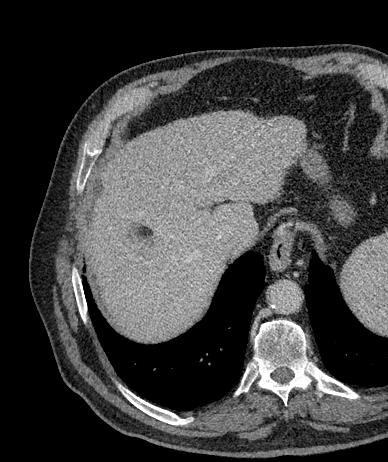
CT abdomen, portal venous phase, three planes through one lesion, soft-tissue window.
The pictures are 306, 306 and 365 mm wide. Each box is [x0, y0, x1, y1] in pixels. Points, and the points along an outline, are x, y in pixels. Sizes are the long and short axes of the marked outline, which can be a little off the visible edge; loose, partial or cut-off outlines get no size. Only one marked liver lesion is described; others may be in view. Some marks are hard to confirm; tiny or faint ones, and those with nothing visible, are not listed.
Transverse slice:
This slice shows a hypoattenuating lesion in the right lobe, about 2.2 x 1.8 cm. Its attenuation is about 40 HU; the adjacent liver is about 90 HU. It is heterogeneous, ranging from about -40 to 85 HU. Position: [127, 226, 152, 248].
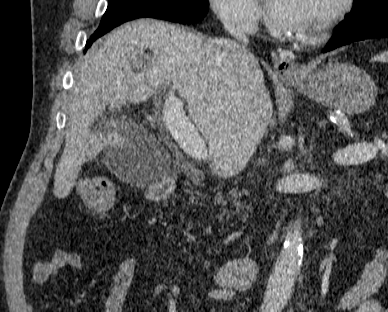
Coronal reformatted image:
2.2 x 1.9 cm. Position: [127, 48, 152, 73].
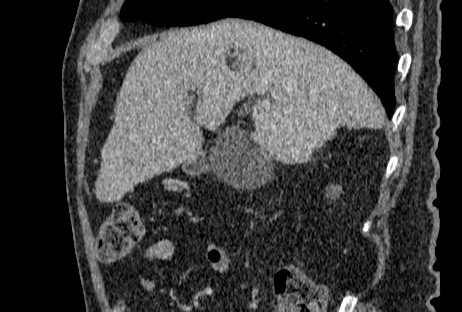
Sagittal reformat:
1.9 x 1.8 cm. Its bounding box is [226, 48, 248, 71].
Conclusion: The lesion has a longest axial diameter of 23 mm over all slices, spans 21 mm from top to bottom and holds about 3.8 mL.